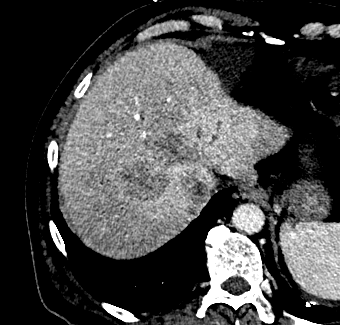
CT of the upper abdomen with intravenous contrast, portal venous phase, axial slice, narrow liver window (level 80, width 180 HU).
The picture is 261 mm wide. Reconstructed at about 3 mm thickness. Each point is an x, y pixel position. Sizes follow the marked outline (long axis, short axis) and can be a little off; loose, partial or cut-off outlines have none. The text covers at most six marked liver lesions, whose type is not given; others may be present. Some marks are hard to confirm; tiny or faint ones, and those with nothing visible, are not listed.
Findings: Three focal liver lesions are marked on this slice. (1) 3.5 x 2.8 cm hypoattenuating lesion mostly in the right hepatic lobe, at (140, 181). (2) Hypoattenuating lesion in the liver, at (172, 146). This slice passes near its upper end. (3) Hypoattenuating lesion, 2.2 x 1.6 cm, in the liver, at (197, 191). Lesion 1 measures about 75 HU against about 100 HU in the liver around it.
Summary: Three liver lesions on this slice. All are hypoattenuating to the liver.